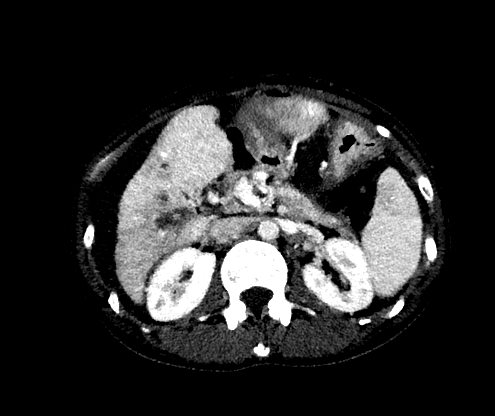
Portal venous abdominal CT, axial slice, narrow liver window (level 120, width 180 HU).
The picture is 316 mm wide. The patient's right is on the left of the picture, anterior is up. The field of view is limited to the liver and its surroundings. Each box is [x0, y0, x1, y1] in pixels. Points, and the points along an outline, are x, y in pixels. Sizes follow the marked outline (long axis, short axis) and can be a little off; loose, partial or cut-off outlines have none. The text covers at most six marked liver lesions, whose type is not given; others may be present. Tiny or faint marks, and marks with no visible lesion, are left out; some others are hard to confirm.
Findings: This slice shows a hypoattenuating focal lesion in the right liver lobe. It is hypoattenuating to the liver parenchyma by about 60 HU (95 versus 155 HU). It enhances unevenly, from about 60 to 140 HU. It is well circumscribed. It lies at (169, 216).
Conclusion: Hypoattenuating focal lesion in the right liver lobe on this slice.